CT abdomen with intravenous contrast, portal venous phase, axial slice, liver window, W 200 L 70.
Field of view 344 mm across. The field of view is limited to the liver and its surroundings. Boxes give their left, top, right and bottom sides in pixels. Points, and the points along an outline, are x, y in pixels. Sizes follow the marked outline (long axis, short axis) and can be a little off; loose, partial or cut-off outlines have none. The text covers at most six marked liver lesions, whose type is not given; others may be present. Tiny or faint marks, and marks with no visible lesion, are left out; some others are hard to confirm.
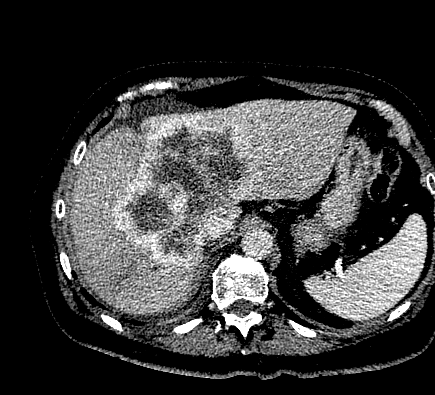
FINDINGS: Large mass with heterogeneous contrast enhancement in the liver. It enhances only in part, measuring from about 10 to 130 HU. Location on the image: (187, 164).
Summary: Large mass with heterogeneous contrast enhancement in the liver.